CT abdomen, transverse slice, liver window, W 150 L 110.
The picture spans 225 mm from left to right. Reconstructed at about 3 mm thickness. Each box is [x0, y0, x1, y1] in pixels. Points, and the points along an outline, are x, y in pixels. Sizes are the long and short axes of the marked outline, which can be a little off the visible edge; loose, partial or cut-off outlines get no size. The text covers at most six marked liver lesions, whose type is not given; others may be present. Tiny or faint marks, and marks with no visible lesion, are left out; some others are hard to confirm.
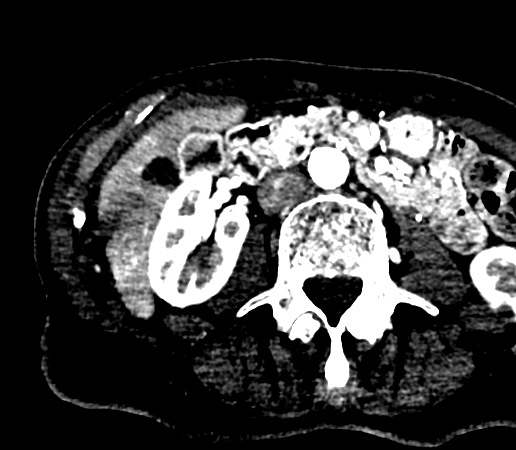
Hypoattenuating focal lesion in the right lobe, about 16 by 13 mm. It is well defined. Its bounding box is [143, 158, 177, 185].